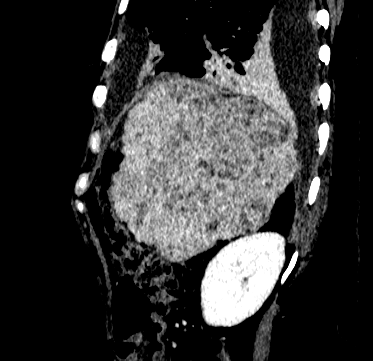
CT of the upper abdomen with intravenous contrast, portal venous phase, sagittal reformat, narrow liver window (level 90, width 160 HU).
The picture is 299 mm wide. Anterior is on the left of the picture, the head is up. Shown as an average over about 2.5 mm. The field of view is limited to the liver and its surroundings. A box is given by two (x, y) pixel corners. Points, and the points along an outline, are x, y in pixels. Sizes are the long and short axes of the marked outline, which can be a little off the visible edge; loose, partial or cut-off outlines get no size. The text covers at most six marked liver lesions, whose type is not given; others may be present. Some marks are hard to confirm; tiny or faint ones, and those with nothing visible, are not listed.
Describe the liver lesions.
This plane shows at least four marked areas, which belong to at least three liver lesions. (1a) Large mildly hypoattenuating part in the right liver lobe, at (252, 139). (1b) Hypoattenuating part, in the right hepatic lobe, at (202, 192). (2) Rounded hypoattenuating, poorly enhancing lesion, 11 by 10 mm, in the right hepatic lobe, outline (212, 220) (216, 220) (218, 222) (215, 231) (209, 231) (206, 228) (208, 222). (3) Hypoattenuating lesion, in the right liver lobe, at (176, 143).
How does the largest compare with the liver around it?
Part 1a's attenuation is about 95 HU; the adjacent liver is about 110 HU. It may consist of adjoining lesions.